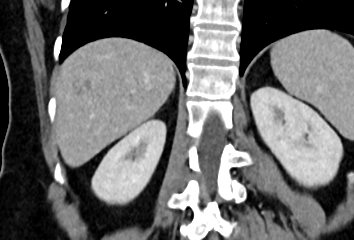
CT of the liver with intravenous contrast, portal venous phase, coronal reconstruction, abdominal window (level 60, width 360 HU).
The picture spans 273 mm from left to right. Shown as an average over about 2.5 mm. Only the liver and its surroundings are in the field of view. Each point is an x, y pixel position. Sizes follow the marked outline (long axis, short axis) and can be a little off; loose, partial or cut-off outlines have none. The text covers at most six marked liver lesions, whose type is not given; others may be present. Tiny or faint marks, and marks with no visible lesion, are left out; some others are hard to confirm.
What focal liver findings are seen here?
This plane shows an oval hypoattenuating lesion in the right lobe, about 15 by 10 mm.
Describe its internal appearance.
It is hypoattenuating to the liver parenchyma by about 25 HU (80 versus 105 HU).